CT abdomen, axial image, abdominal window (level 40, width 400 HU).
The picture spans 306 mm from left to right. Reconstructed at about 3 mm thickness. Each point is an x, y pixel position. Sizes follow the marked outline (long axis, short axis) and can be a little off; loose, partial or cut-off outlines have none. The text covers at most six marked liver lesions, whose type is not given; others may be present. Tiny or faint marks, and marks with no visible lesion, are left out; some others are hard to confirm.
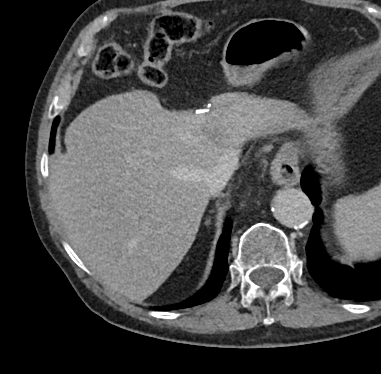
Findings: A hypoattenuating lesion is seen in the liver; it measures about 26 x 21 mm on this slice. Its attenuation is about 65 HU; the adjacent liver is about 85 HU. It lies at (214, 128).
Conclusion: Hypoattenuating lesion in the liver, up to 2.6 cm here.